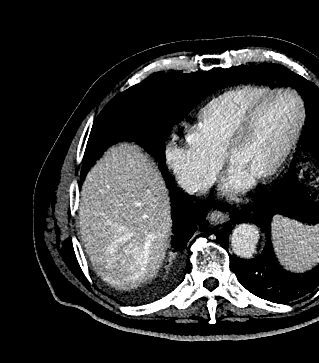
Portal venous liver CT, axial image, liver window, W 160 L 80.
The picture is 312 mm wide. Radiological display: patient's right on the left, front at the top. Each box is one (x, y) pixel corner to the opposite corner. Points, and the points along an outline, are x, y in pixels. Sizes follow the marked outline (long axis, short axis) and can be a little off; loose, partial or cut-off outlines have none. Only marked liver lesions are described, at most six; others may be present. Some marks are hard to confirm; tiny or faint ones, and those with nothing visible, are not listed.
- Findings: There is an almost isoattenuating lesion in the right liver lobe, toward the back. It is larger on the slices below.
- Appearance: It measures about 105 HU against about 110 HU in the liver around it.
- Position: (126, 255).
- Impression: Almost isoattenuating lesion in the right liver lobe on this slice.